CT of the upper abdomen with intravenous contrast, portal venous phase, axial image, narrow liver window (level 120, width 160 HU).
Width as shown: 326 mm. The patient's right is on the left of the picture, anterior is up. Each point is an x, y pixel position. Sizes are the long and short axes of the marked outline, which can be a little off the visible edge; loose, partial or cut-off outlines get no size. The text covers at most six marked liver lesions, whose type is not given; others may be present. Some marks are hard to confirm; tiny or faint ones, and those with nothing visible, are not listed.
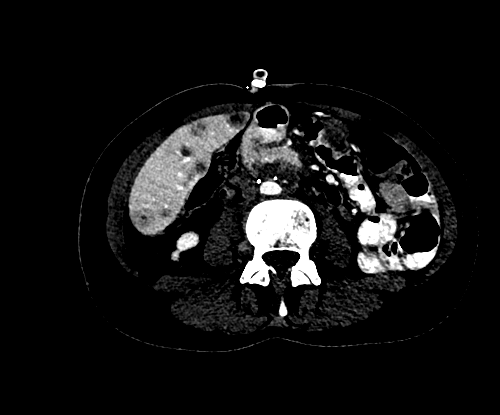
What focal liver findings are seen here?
Six focal liver lesions are marked on this slice. (1) Poorly enhancing, hypoattenuating lesion, 10 x 9 mm, in the liver, at (236, 120). (2) Hypoattenuating lesion, 8 mm, in the right liver lobe, abutting the liver capsule, at (200, 167). (3) Hypoattenuating lesion in the liver, at (200, 128). (4) Hypoattenuating lesion in the right lobe, at (142, 219). It is larger on the slices above. (5) 6 mm hypoattenuating lesion in the right hepatic lobe, toward the front, at (185, 151). (6) 3 mm hypoattenuating lesion in the right lobe, at (165, 213). Lesions 2, 5 and 6 are too small to characterize.
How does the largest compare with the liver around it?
Lesion 1 is hypoattenuating to the liver parenchyma by about 90 HU (45 versus 135 HU).